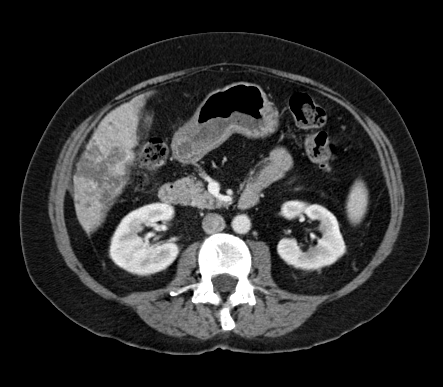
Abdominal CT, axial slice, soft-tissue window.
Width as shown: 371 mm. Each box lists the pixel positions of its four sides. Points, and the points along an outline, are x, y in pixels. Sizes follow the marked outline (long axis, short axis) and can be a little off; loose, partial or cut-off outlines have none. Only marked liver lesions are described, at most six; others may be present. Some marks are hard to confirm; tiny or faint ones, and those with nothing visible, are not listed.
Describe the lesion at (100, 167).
Hypoattenuating lesion in the right hepatic lobe, subcapsular. This slice passes near its lower end. Its attenuation is about 50 HU; the adjacent liver is about 105 HU. It is heterogeneous, ranging from about 25 to 110 HU.
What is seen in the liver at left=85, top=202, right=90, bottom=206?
Hypoattenuating focal lesion in the right lobe, about 0.5 cm. At this size it is too small to characterize.